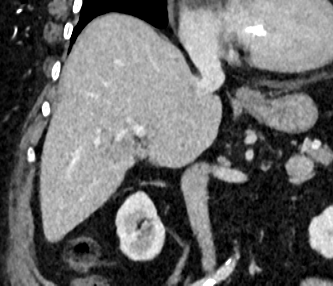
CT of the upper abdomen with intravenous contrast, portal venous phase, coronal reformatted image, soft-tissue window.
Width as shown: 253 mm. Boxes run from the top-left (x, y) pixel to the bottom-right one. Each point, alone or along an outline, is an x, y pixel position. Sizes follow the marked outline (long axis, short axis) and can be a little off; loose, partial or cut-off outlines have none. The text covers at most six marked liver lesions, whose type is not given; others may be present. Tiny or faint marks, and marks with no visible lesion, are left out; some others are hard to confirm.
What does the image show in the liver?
This plane shows an ovoid hypoattenuating focal lesion in the right liver lobe, about 24 by 14 mm.
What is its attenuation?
It is hypoattenuating to the liver parenchyma by about 20 HU (90 versus 110 HU).
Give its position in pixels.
Outline: 124,141 130,141 134,143 136,145 135,152 132,156 128,158 122,158 117,162 112,161 108,157 108,154 105,150 107,147 117,146.